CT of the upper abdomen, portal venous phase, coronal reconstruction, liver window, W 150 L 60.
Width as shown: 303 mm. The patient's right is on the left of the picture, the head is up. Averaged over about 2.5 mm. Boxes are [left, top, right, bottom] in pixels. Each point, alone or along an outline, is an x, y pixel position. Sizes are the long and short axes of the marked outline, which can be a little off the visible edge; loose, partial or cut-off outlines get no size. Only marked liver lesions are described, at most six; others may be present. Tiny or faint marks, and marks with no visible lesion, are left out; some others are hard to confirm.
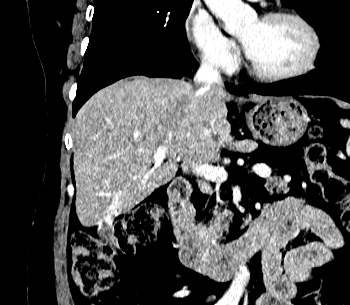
Three focal liver lesions are marked on this plane. (1) Hypoattenuating lesion, in the right lobe, subcapsular, at (104, 226). (2) Hypoattenuating focal lesion, in the liver, at (196, 87). (3) 0.6 cm hypoattenuating focal lesion in the left liver lobe, within [213, 135, 218, 140]. At this size, lesion 3 is too small to characterize.